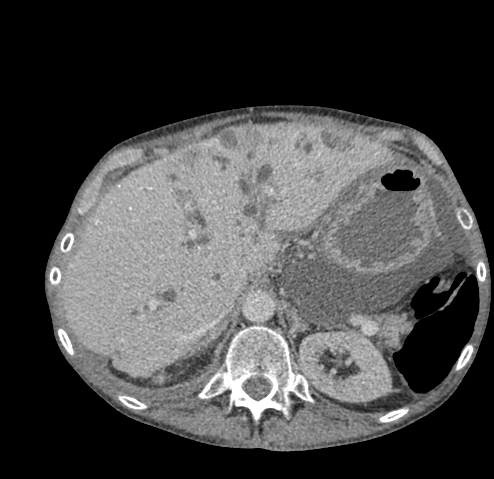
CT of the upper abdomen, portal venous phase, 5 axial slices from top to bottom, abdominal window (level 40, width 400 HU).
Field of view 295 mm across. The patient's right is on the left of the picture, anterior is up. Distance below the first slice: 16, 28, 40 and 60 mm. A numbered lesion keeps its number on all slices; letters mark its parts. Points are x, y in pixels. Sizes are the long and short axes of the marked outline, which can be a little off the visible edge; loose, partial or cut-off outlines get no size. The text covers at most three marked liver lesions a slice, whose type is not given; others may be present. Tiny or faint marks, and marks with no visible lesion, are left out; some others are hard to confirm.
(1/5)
This slice shows four marked areas, which belong to three liver lesions. (1a) Hypoattenuating part in the left liver lobe, at (248, 138). This slice passes near its upper end. (1b) Hypoattenuating part, in the liver, at (188, 158). This slice passes near its upper end. (2) Poorly enhancing, hypoattenuating lesion, in the left lobe, at (333, 140). Part 1a is hypoattenuating to the liver parenchyma by about 30 HU (70 versus 100 HU).
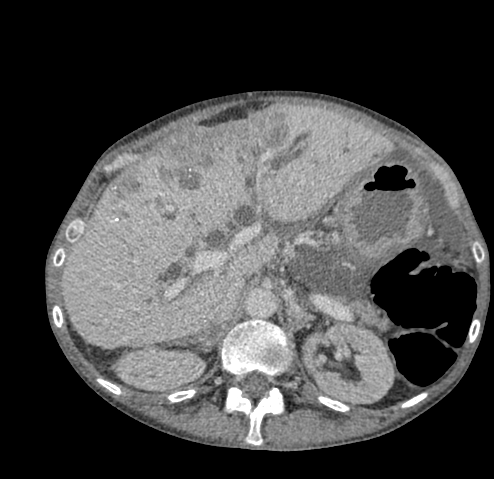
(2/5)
Two focal liver lesions are marked on this slice. (1) Large hypoattenuating mass lesion mainly in the left lobe, subcapsular, at (187, 152). (3) 17 x 12 mm hypoattenuating lesion in the liver, at (126, 185). Lesion 1's attenuation is about 75 HU; the adjacent liver is about 105 HU. It could be a cluster of lesions or two adjacent lesions that have merged.
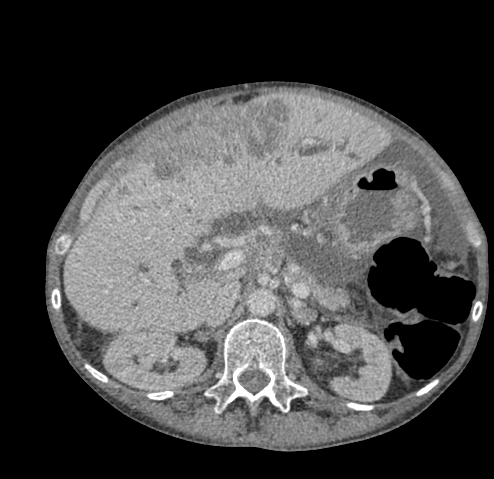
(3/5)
Two focal liver lesions are marked on this slice. (1) 89 x 34 mm hypoattenuating mass mostly in the left hepatic lobe, at (258, 129). (3) Hypoattenuating focal lesion in the right liver lobe, at (123, 190). It is larger on the slices above. Lesion 1 measures about 70 HU against about 100 HU in the liver around it.
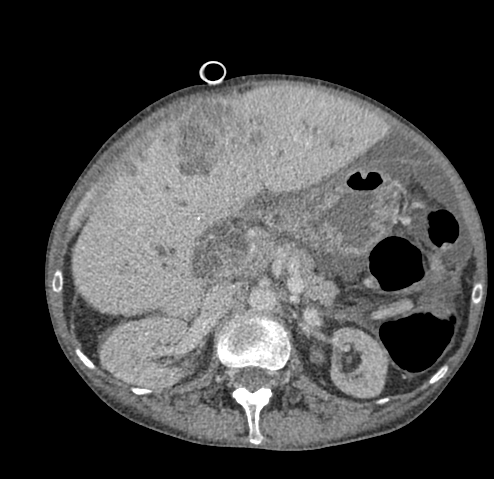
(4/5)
This slice shows at least two marked liver lesions. (1) Large lobulated hypoattenuating mass lesion mostly in the left hepatic lobe, at (198, 141). (4) Hypoattenuating lesion in the liver, at (132, 170). Lesion 1's attenuation is about 60 HU; the adjacent liver is about 100 HU. It enhances only in part, measuring from about 30 to 100 HU.
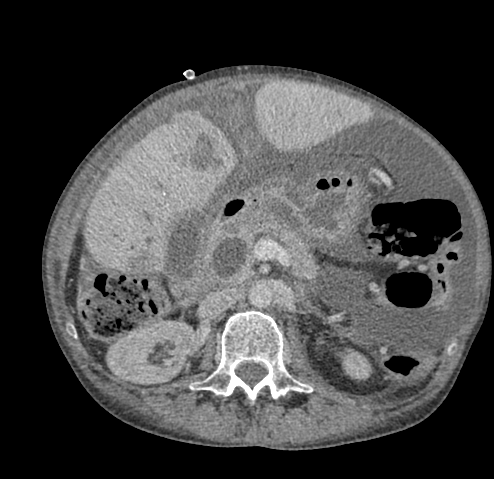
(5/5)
This slice shows two marked liver lesions. (1) Rounded hypoattenuating lesion, mostly in the left hepatic lobe, at (202, 155). It is larger on the slices above. (5) Hypoattenuating focal lesion in the right hepatic lobe, at (143, 262). Lesion 1 is hypoattenuating to the liver parenchyma by about 45 HU (55 versus 100 HU). It enhances only in part, measuring from about 25 to 90 HU.
Impression: These slices show six marked liver lesions in both lobes.